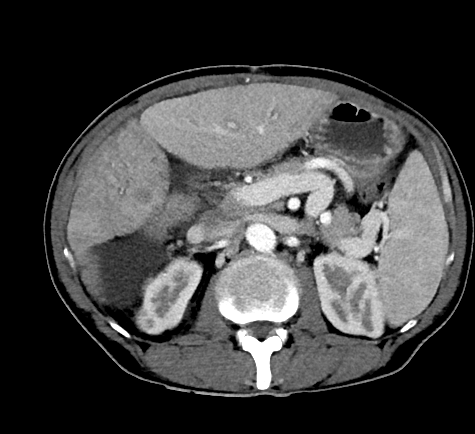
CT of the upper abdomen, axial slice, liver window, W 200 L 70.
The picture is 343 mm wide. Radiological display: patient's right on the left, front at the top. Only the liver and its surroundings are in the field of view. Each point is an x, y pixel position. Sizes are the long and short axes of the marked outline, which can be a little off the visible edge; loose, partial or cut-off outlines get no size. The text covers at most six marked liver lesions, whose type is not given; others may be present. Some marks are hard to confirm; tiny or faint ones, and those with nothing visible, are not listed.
Description: A round slightly hypoattenuating lesion is seen in the right liver lobe; it measures about 13 x 12 mm on this slice. It is hypoattenuating to the liver parenchyma by about 15 HU (65 versus 80 HU). Position: (144, 195).
Impression: Round slightly hypoattenuating lesion, 1.3 cm, in the right liver lobe.